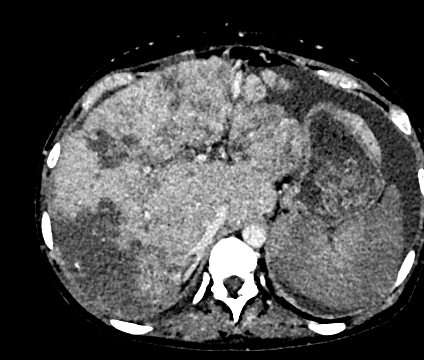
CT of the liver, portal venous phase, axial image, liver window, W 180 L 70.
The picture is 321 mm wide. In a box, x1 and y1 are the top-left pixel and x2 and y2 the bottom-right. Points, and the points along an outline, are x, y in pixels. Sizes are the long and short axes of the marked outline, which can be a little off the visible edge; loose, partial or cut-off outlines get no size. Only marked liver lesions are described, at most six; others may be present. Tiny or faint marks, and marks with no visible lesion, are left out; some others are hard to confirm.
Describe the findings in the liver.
This slice shows at least six marked areas, which belong to at least two liver lesions. (1a) Large hypoattenuating part in the right hepatic lobe, at (101, 247). (1b) Large hypoattenuating part mainly in the right lobe, at (111, 152). (1c) Lobulated hypoattenuating part in the liver, at (173, 82). (1d) Mildly hypoattenuating part in the liver, at (174, 134). (1e) Hypoattenuating part in the right lobe, at (154, 185). (2) Hypoattenuating focal lesion, in the left lobe, at (221, 72).
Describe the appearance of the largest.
Part 1a's attenuation is about 45 HU; the adjacent liver is about 90 HU. It enhances only in part, measuring from about 25 to 90 HU.